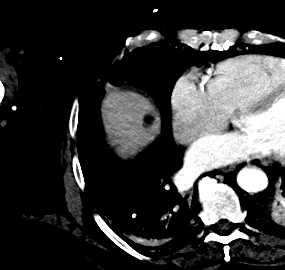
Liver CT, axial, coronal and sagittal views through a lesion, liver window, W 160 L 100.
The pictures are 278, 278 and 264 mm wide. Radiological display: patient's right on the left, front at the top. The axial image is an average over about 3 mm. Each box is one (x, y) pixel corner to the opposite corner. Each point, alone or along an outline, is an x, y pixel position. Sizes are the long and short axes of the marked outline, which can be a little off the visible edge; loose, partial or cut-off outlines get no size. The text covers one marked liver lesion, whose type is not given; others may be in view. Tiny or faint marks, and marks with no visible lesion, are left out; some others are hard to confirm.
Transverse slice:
Hypoattenuating focal lesion in the right hepatic lobe, about 1.5 x 1.2 cm. It measures about 15 HU against about 100 HU in the liver around it. Its bounding box is (143, 113) to (154, 127).
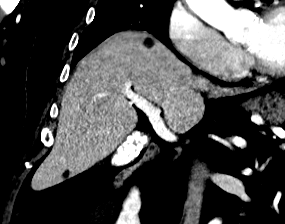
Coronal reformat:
1.2 x 1.1 cm. It lies within (143, 37) to (154, 47).
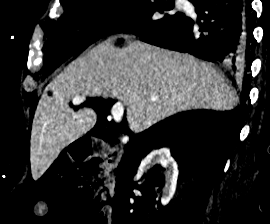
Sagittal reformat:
1.4 x 1.1 cm. It lies within (113, 37) to (126, 47).
IMPRESSION: The lesion is 1.2 x 1.5 x 1.1 cm in extent (transverse x anteroposterior x craniocaudal), about 0.96 mL.